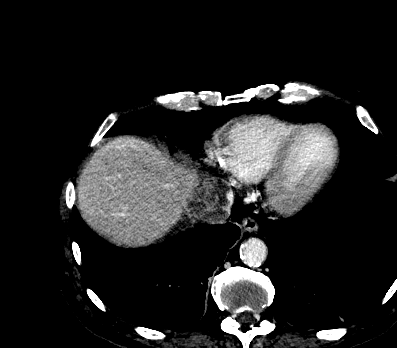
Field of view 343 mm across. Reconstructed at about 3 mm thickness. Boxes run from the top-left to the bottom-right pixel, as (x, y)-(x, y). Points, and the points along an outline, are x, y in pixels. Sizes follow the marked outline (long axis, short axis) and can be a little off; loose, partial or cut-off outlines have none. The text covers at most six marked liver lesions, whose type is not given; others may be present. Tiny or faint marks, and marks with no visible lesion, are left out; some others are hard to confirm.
Portal venous liver CT, axial image, liver window.
FINDINGS: There is a hypoattenuating lesion in the liver. It is larger on the slices below. Its attenuation is about 65 HU; the adjacent liver is about 100 HU. Position: (209, 194).
Summary: Hypoattenuating lesion in the liver.